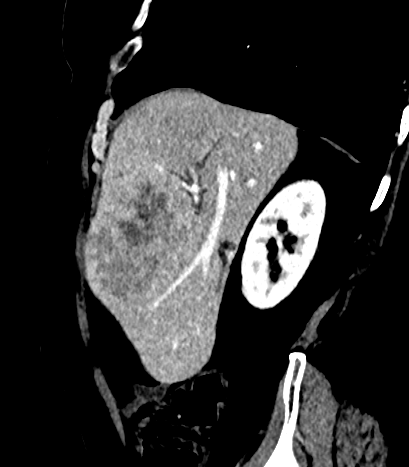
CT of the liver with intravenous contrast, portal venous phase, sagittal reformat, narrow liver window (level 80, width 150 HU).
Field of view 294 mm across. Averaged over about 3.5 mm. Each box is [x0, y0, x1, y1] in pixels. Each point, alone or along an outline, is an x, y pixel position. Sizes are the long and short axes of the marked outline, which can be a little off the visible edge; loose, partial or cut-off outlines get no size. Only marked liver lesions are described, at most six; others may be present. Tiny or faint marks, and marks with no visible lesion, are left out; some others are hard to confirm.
Findings: There is a lobulated hypoattenuating mass lesion in the liver, measuring about 8.4 x 5.4 cm overall. It is hypoattenuating to the liver parenchyma by about 20 HU (80 versus 100 HU). It may consist of adjoining lesions. Its edge follows 142,185 151,186 154,192 164,193 166,209 181,233 174,247 166,252 156,267 155,286 124,298 115,297 100,290 92,276 91,237 101,228 112,228 119,218 132,215 130,203 138,197.
Summary: Lobulated hypoattenuating mass lesion in the liver, 8.4 cm on this plane.